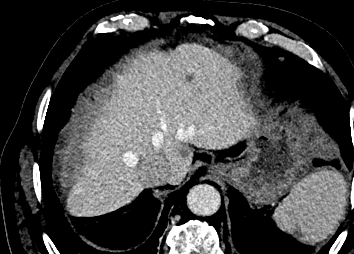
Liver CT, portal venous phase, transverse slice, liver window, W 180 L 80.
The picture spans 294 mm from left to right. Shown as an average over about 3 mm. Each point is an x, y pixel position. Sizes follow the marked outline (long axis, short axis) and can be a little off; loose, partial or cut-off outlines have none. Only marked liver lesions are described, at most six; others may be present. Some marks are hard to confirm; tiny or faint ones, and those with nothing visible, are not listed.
Findings: There is a hypoattenuating lesion in the left liver lobe. This slice passes near its lower end. Position: (189, 77).
Impression: Hypoattenuating lesion in the left liver lobe on this slice.